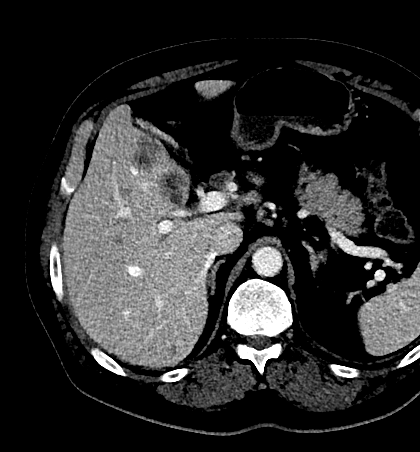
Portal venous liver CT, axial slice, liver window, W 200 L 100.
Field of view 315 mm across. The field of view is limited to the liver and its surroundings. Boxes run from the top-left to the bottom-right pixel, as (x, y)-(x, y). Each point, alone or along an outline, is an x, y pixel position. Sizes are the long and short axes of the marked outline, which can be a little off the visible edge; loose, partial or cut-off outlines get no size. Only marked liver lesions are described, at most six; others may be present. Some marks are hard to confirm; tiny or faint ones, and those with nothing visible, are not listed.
FINDINGS: This slice shows three marked areas, which belong to two liver lesions. (1a) Round hypoattenuating part, 27 x 24 mm, in the liver, within (158, 171)-(189, 205). (1b) Hypoattenuating part, 25 x 18 mm, in the liver, within (134, 136)-(160, 168). (2) Hypoattenuating lesion, 6 mm, in the right liver lobe, posteriorly, within (170, 346)-(176, 354). Part 1a is hypoattenuating to the liver parenchyma by about 45 HU (70 versus 115 HU). It is partially enhancing, ranging from about 35 to 100 HU.
IMPRESSION: Multiple liver lesions, up to 2.7 cm here. All are hypoattenuating to the liver.